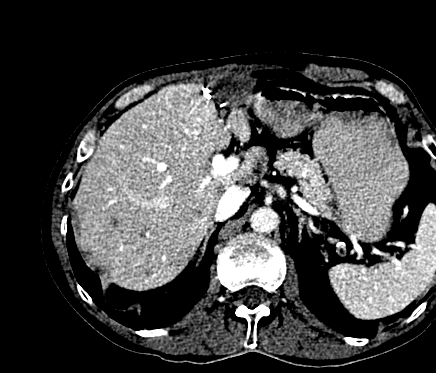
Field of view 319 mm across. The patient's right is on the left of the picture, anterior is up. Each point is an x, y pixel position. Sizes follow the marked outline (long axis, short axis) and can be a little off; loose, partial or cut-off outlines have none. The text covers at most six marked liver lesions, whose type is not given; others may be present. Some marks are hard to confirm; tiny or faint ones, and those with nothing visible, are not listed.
CT of the liver with intravenous contrast, portal venous phase, axial image, liver window.
Description: Two marked liver lesions are seen on this slice. (1) Hypoattenuating lesion, 6 mm, in the right liver lobe, at (114, 222). (2) Hypoattenuating lesion, 4 mm, in the liver, at (196, 212). At this size, both are too small to characterize.
Impression: Multiple liver lesions, up to 6 mm here.